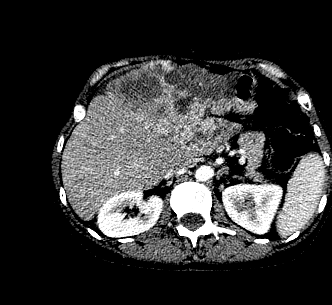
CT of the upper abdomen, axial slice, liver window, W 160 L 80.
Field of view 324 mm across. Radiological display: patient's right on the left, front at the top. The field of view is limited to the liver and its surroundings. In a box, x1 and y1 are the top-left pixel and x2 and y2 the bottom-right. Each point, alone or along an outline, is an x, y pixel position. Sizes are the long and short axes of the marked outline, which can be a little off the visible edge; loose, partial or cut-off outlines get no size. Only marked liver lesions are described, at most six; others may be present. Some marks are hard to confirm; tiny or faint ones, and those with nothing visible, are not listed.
On this image: This slice shows two marked liver lesions. (1) Hypoattenuating mass lesion mostly in the left hepatic lobe, 11.5 x 4.4 cm overall, within x1=111 y1=67 x2=228 y2=113. (2) Hypoattenuating lesion in the liver, at (201, 138). Lesion 1's attenuation is about 50 HU; the adjacent liver is about 85 HU. Its outline is notched, as when neighboring lesions touch.
IMPRESSION: Multiple liver lesions, up to 11.5 cm here.